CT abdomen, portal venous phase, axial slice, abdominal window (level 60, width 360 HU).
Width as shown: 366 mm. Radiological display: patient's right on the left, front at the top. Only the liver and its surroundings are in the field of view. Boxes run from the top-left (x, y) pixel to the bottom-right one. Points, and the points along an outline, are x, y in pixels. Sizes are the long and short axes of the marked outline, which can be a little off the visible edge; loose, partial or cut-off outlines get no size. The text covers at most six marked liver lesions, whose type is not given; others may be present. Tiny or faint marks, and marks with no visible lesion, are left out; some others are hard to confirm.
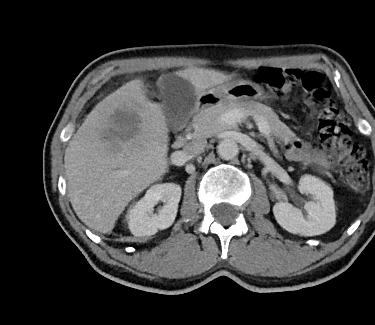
FINDINGS: A hypoattenuating, poorly enhancing lesion is seen in the right lobe. This slice passes near its lower end. Its attenuation is about 50 HU; the adjacent liver is about 85 HU. It lies at (122, 133).
Impression: Hypoattenuating, poorly enhancing lesion in the right lobe.